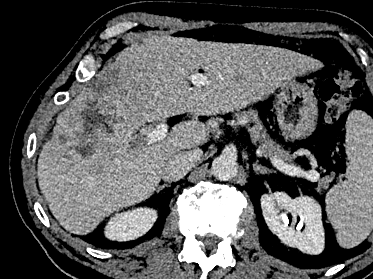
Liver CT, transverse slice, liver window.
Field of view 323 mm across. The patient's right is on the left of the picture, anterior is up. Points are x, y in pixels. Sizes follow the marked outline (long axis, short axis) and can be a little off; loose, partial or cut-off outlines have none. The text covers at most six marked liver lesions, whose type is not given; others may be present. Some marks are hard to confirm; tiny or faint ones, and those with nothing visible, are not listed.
This slice shows at least two marked liver lesions. (1) Large hypoattenuating lesion in the right lobe, at (96, 118). (2) Hypoattenuating focal lesion, 1.7 x 1.4 cm, in the right liver lobe, at (139, 140). Lesion 1's attenuation is about 55 HU; the adjacent liver is about 80 HU. It may consist of adjoining lesions.